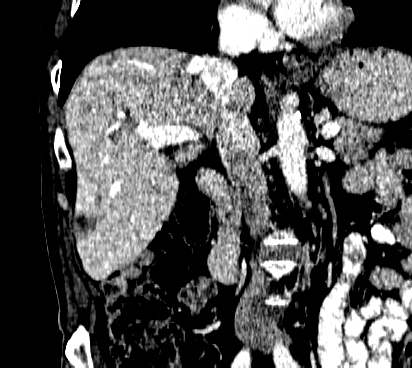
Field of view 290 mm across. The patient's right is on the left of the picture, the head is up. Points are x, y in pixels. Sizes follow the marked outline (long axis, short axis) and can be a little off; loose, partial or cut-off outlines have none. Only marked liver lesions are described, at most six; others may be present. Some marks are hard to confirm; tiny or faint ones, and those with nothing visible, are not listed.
CT of the upper abdomen with intravenous contrast, portal venous phase, coronal reformatted image, narrow liver window (level 100, width 150 HU).
This plane shows two marked liver lesions. (1) Hypoattenuating focal lesion, 1.6 x 1.5 cm, in the right hepatic lobe, at (84, 224). (2) Hypoattenuating lesion, in the right liver lobe, at (115, 136). Lesion 1 is hypoattenuating to the liver parenchyma by about 65 HU (65 versus 130 HU).